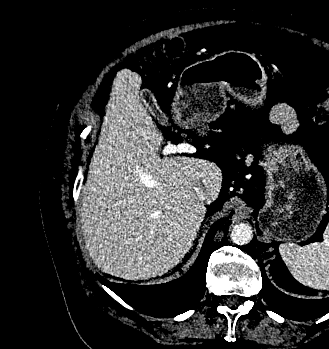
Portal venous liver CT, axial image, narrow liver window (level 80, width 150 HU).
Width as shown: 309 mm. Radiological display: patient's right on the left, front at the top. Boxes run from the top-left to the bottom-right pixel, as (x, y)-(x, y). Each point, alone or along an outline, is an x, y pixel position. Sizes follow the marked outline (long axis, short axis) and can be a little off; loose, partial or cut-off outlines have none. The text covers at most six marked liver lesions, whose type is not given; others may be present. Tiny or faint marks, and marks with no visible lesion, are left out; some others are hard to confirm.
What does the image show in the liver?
No marked lesion here. Liver attenuation is about 100 HU.